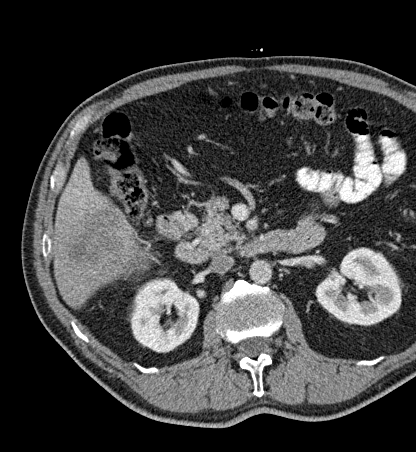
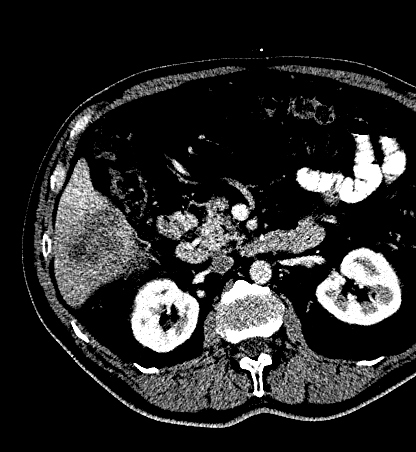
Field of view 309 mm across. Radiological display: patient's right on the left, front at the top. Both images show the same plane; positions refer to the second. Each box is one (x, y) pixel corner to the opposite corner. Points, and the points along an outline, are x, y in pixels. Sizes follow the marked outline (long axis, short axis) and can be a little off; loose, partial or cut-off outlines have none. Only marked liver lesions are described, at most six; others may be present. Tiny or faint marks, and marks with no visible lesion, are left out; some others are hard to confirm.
CT abdomen with intravenous contrast, portal venous phase, transverse slice, shown in an abdominal window and a narrow liver window.
{"findings": "Oval hypoattenuating mass lesion in the right liver lobe. This slice passes near its lower end.", "appearance": "It measures about 50 HU against about 75 HU in the liver around it.", "position": "(98, 234).", "impression": "Oval hypoattenuating mass lesion in the right liver lobe on this slice."}